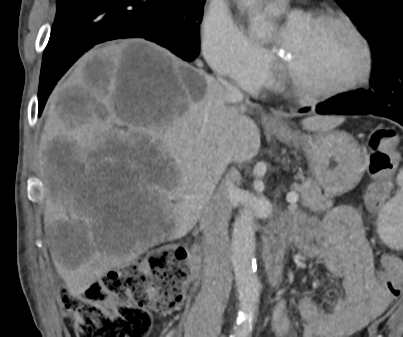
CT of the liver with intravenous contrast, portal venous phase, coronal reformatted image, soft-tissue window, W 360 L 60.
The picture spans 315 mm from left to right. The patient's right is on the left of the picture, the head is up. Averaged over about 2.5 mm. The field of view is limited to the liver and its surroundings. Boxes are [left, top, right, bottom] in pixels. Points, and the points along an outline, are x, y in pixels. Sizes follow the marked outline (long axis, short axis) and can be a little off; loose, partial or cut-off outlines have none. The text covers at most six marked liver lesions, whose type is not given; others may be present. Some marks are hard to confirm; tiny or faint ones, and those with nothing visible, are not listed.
One marked liver lesion appears as two separate parts on this plane. (1a) Large lobulated hypoattenuating, poorly enhancing part in the right lobe, at (117, 183). (1b) Poorly enhancing, hypoattenuating part, 12.0 x 7.0 cm, mainly in the right lobe, abutting the liver capsule, outline 132,41 155,46 178,63 198,70 206,83 202,98 190,101 182,114 161,128 132,126 113,114 104,119 93,117 73,126 60,118 55,109 57,92 81,84 84,65 93,56 109,55 118,58 124,47. Part 1a is hypoattenuating to the liver parenchyma by about 45 HU (35 versus 80 HU). It could be a cluster of lesions or two adjacent lesions that have merged.